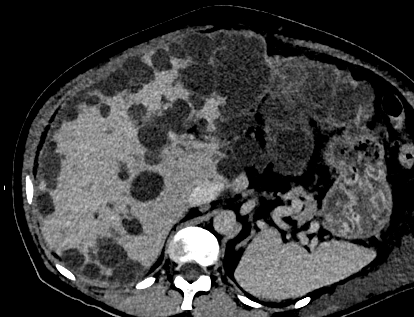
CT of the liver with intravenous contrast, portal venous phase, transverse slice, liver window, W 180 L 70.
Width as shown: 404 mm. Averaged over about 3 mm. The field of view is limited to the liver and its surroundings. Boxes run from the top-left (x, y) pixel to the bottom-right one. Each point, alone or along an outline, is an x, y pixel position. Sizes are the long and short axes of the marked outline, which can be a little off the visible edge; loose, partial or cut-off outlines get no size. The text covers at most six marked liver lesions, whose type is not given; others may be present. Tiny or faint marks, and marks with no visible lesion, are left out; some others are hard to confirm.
- Findings: There are 13 marked areas on this slice; they are parts of three liver lesions. (1a) Large hypoattenuating part mainly in the left lobe, at (233, 69). (1b) Hypoattenuating part in the right liver lobe, 8.0 x 5.1 cm overall, outline 112,229 119,231 120,242 127,255 141,268 141,273 132,279 120,282 112,270 105,267 102,279 89,280 83,274 77,274 63,259 64,251 74,249 89,261 97,239. (1c) 3.6 x 3.0 cm round hypoattenuating part in the liver, within (130, 170) to (163, 201). (1d) Hypoattenuating part, 4.5 x 2.2 cm, in the right hepatic lobe, within (41, 143) to (62, 188). (1e) Oval hypoattenuating part, 2.4 x 1.7 cm, in the right lobe, within (37, 192) to (53, 215). (1f) 2.3 x 1.7 cm ovoid hypoattenuating part in the right liver lobe, toward the back, within (122, 216) to (142, 235).
- Appearance: Part 1a is hypoattenuating to the liver parenchyma by about 60 HU (15 versus 75 HU). It could be a cluster of lesions or two adjacent lesions that have merged.
- Impression: Multiple liver lesions in both lobes. All are hypoattenuating to the liver.